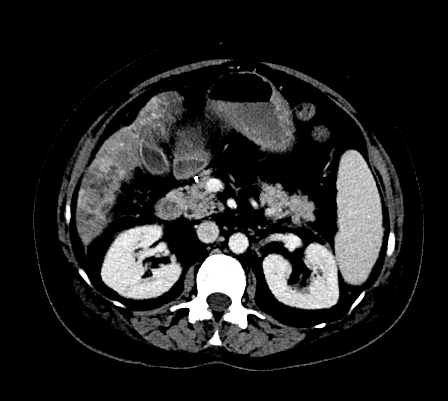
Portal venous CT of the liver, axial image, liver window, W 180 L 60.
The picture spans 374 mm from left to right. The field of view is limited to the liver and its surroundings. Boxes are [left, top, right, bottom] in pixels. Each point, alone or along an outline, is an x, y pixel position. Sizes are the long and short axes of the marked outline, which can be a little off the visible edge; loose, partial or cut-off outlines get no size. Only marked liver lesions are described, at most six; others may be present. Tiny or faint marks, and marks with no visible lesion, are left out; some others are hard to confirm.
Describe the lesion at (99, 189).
Lobulated hypoattenuating, poorly enhancing lesion in the right liver lobe, subcapsular. It measures about 45 HU against about 100 HU in the liver around it. It could be a cluster of lesions or two adjacent lesions that have merged.
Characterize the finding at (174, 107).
Rounded hypoattenuating focal lesion in the left hepatic lobe, subcapsular. This slice passes near its lower end. Its attenuation is about 25 HU; the adjacent liver is about 100 HU.